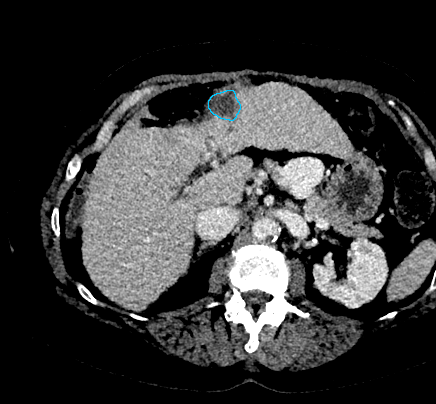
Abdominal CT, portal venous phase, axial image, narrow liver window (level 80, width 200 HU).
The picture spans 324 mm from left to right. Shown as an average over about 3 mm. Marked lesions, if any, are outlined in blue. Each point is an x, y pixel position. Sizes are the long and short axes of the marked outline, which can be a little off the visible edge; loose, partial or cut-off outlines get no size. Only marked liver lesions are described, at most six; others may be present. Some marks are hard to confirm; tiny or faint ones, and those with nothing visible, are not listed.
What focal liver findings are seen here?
This slice shows a rounded poorly enhancing, hypoattenuating lesion in the left lobe, about 2.3 x 2.1 cm.
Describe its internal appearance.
It is hypoattenuating to the liver parenchyma by about 65 HU (40 versus 105 HU).